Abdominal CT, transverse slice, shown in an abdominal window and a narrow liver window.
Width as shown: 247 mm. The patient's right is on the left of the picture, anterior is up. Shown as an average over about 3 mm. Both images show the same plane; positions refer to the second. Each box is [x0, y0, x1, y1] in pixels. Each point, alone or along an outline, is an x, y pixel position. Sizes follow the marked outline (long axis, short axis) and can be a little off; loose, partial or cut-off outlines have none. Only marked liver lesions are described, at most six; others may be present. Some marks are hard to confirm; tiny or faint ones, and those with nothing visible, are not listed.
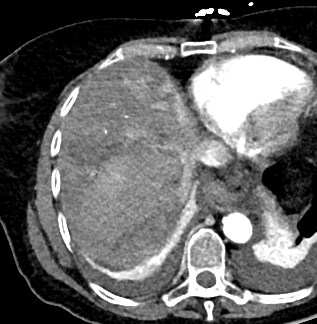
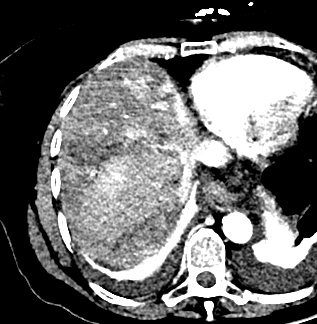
Description: There is a large heterogeneous lesion mainly in the right lobe. Its attenuation is heterogeneous, from about 35 to 105 HU. Location on the image: (121, 197).
Impression: Large heterogeneous lesion mainly in the right lobe.